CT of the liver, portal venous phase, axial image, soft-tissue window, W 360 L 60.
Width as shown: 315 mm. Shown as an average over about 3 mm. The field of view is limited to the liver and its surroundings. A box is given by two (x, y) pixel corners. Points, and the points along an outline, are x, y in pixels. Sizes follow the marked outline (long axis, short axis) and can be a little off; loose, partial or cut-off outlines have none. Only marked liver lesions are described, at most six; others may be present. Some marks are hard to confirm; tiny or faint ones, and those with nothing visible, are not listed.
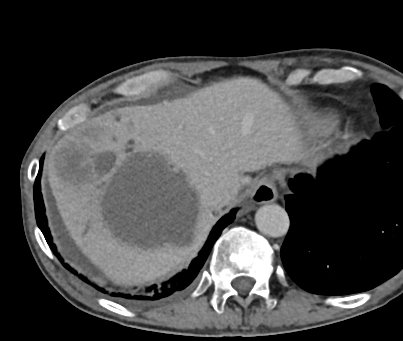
- Findings: This slice shows two marked areas that join into one lesion outside it. (1a) Hypoattenuating part, 12.7 x 7.4 cm overall, mostly in the right hepatic lobe, within (54, 141)-(198, 249). (1b) 1.5 x 1.0 cm hypoattenuating part in the right liver lobe, within (83, 127)-(101, 140).
- Appearance: Part 1a is hypoattenuating to the liver parenchyma by about 60 HU (30 versus 90 HU). It may consist of adjoining lesions.